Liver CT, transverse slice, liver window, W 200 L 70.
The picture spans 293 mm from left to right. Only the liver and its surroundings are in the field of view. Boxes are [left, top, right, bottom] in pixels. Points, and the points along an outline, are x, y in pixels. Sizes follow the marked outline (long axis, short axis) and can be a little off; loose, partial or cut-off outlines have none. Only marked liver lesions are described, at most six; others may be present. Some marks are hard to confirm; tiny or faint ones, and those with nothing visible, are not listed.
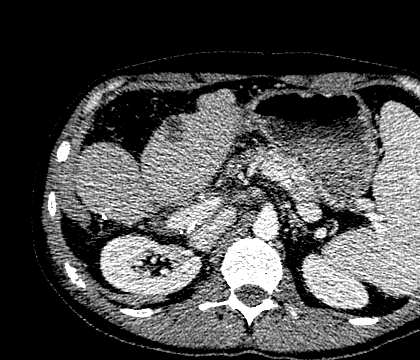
{"findings": "A hypoattenuating lesion is seen in the liver, subcapsular; it measures about 17 by 15 mm on this slice.", "appearance": "It measures about 40 HU against about 90 HU in the liver around it.", "position": "[164, 118, 183, 141].", "impression": "Hypoattenuating lesion in the liver, up to 1.7 cm here."}